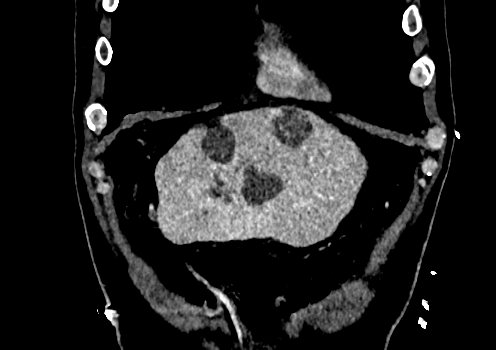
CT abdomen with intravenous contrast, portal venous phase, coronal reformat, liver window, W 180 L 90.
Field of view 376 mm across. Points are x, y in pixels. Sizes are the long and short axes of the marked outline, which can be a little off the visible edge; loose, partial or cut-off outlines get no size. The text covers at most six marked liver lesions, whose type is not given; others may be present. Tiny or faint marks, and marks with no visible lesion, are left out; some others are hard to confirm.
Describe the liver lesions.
There are four marked areas on this plane; they are parts of two liver lesions. (1) 31 by 29 mm rounded hypoattenuating, poorly enhancing mass lesion in the left liver lobe, at (292, 127). (2a) Round hypoattenuating part, in the left hepatic lobe, at (258, 188). This plane passes near its edge. (2b) Poorly enhancing, hypoattenuating part in the left liver lobe, at (221, 152). This plane passes near its edge. (2c) Hypoattenuating part, in the left liver lobe, at (228, 194). Only its margin lies in this plane.
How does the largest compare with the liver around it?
Lesion 1 is hypoattenuating to the liver parenchyma by about 55 HU (50 versus 105 HU).